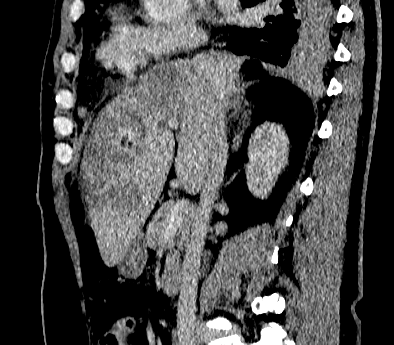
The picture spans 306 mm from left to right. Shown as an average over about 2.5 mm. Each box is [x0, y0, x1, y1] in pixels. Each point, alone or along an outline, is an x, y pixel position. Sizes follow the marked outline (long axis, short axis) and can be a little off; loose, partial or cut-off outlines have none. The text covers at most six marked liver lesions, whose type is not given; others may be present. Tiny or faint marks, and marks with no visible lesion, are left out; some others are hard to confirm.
Liver CT, sagittal reformat, narrow liver window (level 60, width 160 HU).
FINDINGS: One marked liver lesion appears as two separate parts on this plane. (1a) Slightly hypoattenuating part in the liver, 83 x 53 mm overall, outline 126,108 141,117 144,127 142,150 130,161 109,161 108,182 117,185 131,181 140,193 140,202 135,209 128,211 109,204 89,206 78,174 89,147 94,123 102,114 118,117. (1b) Slightly hypoattenuating part in the liver, at (169, 77). Part 1a measures about 55 HU against about 70 HU in the liver around it. It could be a cluster of lesions or two adjacent lesions that have merged.